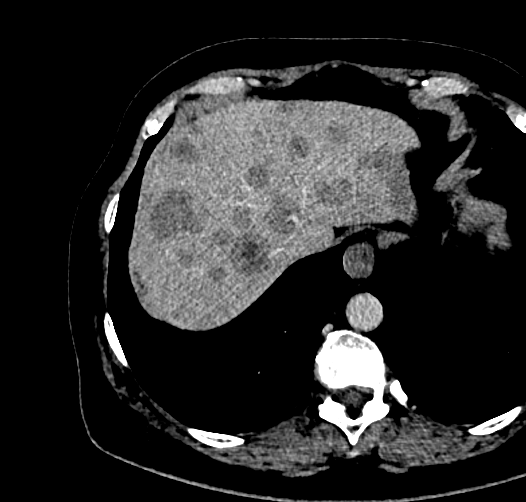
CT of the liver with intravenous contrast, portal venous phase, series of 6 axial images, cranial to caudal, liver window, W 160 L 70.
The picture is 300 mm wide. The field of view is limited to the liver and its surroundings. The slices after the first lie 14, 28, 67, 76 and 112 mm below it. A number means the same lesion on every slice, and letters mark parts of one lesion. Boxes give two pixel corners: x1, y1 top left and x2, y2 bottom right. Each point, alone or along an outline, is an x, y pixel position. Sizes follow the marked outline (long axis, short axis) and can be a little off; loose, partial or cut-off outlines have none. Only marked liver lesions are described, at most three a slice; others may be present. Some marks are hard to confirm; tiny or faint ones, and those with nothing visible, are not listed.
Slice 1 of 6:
There are at least nine marked areas on this slice; they are parts of at least six liver lesions. (1a) Hypoattenuating part, mainly in the right lobe, at (247, 252). (2a) 3.5 x 3.2 cm round hypoattenuating part in the right liver lobe, within x1=145 y1=189 x2=203 y2=240. (1b) Faintly hypoattenuating part, in the liver, at (262, 176). Part 1a's attenuation is about 60 HU; the adjacent liver is about 80 HU. It could be a cluster of lesions or two adjacent lesions that have merged.
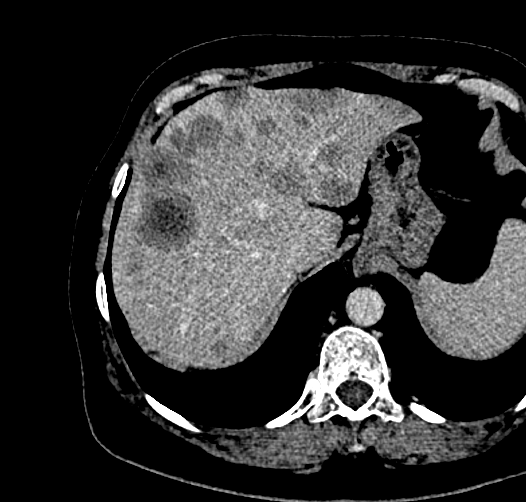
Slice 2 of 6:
This slice shows at least eight marked areas, which belong to at least six liver lesions. (2a) Hypoattenuating part mostly in the right hepatic lobe, 8.2 x 3.7 cm overall, outline 199,115 215,118 222,126 223,134 216,144 197,148 188,159 190,176 181,188 195,204 196,230 183,246 160,250 142,242 135,230 141,203 147,192 139,174 139,164 151,151 166,147 175,130 184,129. (1) Hypoattenuating mass lesion in the liver, at (289, 180). This slice passes near its lower end. (3a) Hypoattenuating part, 2.9 x 1.5 cm, in the left liver lobe, abutting the liver capsule, within x1=293 y1=92 x2=339 y2=125. Part 2a measures about 50 HU against about 80 HU in the liver around it. It could be a cluster of lesions or two adjacent lesions that have merged.
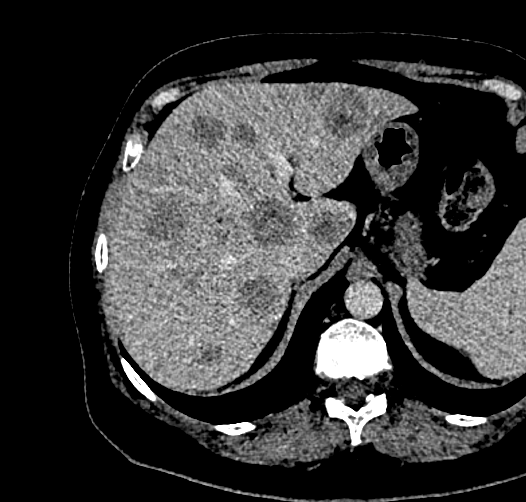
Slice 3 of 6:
This slice shows eight marked areas, which belong to six liver lesions. (3) 4.1 x 3.0 cm hypoattenuating mass in the left lobe, subcapsular, within x1=305 y1=84 x2=368 y2=137. (4) Rounded hypoattenuating lesion, 2.9 x 2.7 cm, in the liver, within x1=248 y1=197 x2=295 y2=244. (5) Hypoattenuating lesion, 2.4 x 2.3 cm, in the right liver lobe, within x1=238 y1=276 x2=278 y2=316. Lesion 3 measures about 55 HU against about 75 HU in the liver around it.
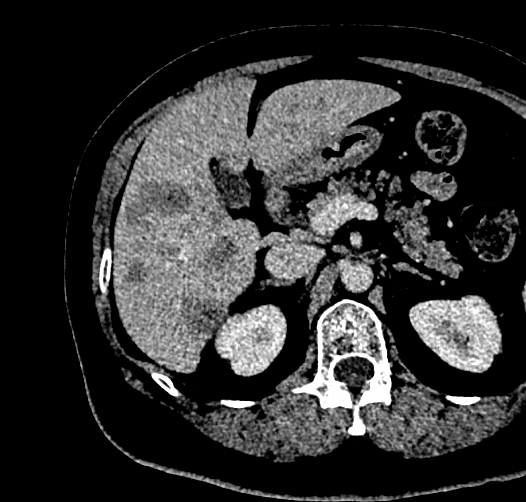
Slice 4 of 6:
This slice shows at least five marked areas, which belong to at least four liver lesions. (6a) Lobulated hypoattenuating part in the right lobe, at (168, 199). (7) Round poorly enhancing, hypoattenuating lesion, 2.6 x 2.4 cm, in the right hepatic lobe, within x1=181 y1=298 x2=222 y2=337. (6b) Hypoattenuating part, 2.3 x 1.6 cm, in the right hepatic lobe, within x1=203 y1=236 x2=237 y2=271. Part 6a's attenuation is about 55 HU; the adjacent liver is about 80 HU. It could be a cluster of lesions or two adjacent lesions that have merged.
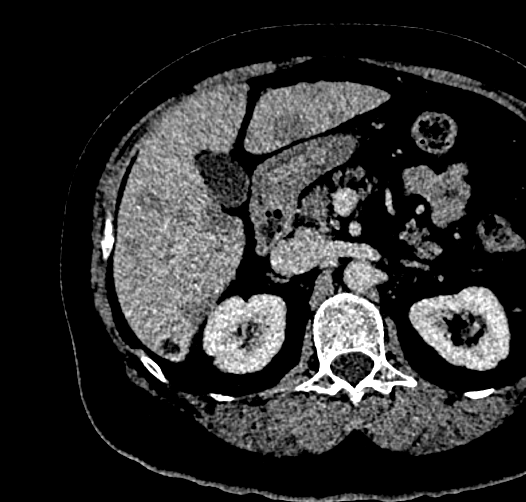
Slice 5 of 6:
At least six marked liver lesions are seen on this slice. (6) Large hypoattenuating mass, in the right hepatic lobe, at (212, 217). (8) 2.2 x 1.8 cm slightly hypoattenuating focal lesion mainly in the left lobe, within x1=273 y1=108 x2=308 y2=141. (7) 1.5 x 1.4 cm round hypoattenuating focal lesion in the right hepatic lobe, within x1=179 y1=301 x2=204 y2=325. Lesion 6 measures about 60 HU against about 80 HU in the liver around it. Its outline is notched, as when neighboring lesions touch.
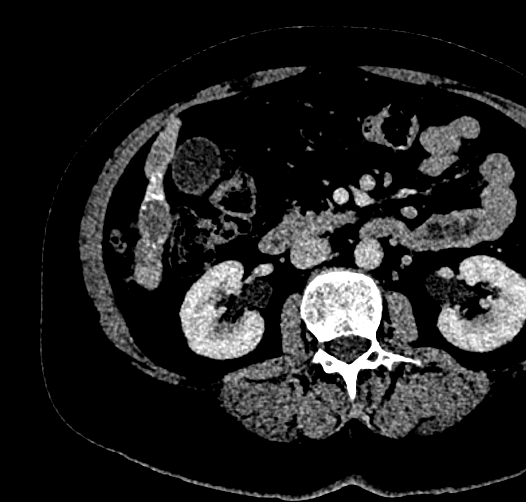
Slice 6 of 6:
Two marked liver lesions are seen on this slice. (9) 2.5 x 1.4 cm oval focal lesion in the right lobe, subcapsular, within x1=143 y1=198 x2=168 y2=240. (10) Mildly hypoattenuating lesion, in the right liver lobe, abutting the liver capsule, at (156, 155).
Conclusion: More than 15 liver lesions are marked in the scan in both lobes. The largest is 8.2 x 8.0 x 6.5 cm in extent (transverse x anteroposterior x craniocaudal), about 60 mL.